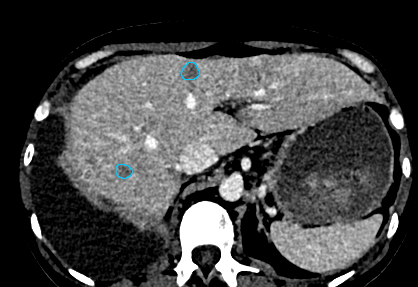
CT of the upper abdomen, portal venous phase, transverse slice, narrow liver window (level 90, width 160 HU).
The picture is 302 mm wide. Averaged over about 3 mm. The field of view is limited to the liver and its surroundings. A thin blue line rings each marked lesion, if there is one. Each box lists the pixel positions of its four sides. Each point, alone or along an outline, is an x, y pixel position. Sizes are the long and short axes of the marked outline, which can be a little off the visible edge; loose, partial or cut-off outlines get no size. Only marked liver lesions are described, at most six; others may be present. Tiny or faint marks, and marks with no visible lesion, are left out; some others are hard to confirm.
Two marked liver lesions are seen on this slice. (1) Round hypoattenuating lesion, 1.3 x 1.1 cm, in the left lobe, at (190, 71). (2) Hypoattenuating lesion, 1.1 x 0.9 cm, in the right hepatic lobe, at (123, 171). Lesion 1 is hypoattenuating to the liver parenchyma by about 35 HU (70 versus 105 HU).